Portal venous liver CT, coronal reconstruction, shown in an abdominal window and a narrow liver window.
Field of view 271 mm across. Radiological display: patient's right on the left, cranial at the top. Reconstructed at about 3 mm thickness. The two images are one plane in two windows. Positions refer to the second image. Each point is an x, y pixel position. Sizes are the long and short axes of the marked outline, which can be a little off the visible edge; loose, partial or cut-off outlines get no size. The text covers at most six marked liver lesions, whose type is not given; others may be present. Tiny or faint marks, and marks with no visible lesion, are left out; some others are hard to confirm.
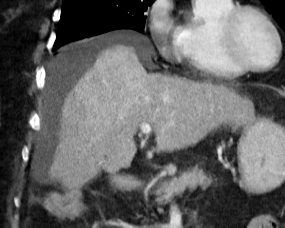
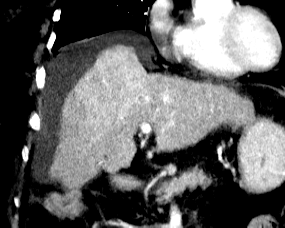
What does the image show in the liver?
Large lobulated slightly hyperattenuating lesion in the liver.
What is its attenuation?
Its attenuation is about 100 HU; the adjacent liver is about 85 HU. It may consist of adjoining lesions.
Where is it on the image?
Position: (109, 92).